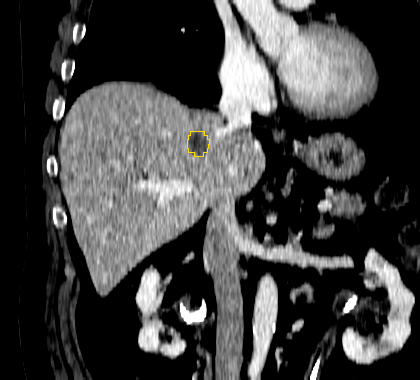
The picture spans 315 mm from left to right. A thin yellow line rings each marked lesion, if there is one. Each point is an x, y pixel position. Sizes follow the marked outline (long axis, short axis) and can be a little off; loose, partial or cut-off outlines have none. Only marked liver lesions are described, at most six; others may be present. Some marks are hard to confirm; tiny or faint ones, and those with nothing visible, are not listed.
CT of the upper abdomen with intravenous contrast, portal venous phase, coronal reformatted image, liver window.
Description: There is a hypoattenuating, poorly enhancing lesion in the liver, measuring about 19 x 16 mm. It is hypoattenuating to the liver parenchyma by about 60 HU (55 versus 115 HU). It is well circumscribed.
IMPRESSION: Hypoattenuating, poorly enhancing lesion, 1.9 cm, in the liver.